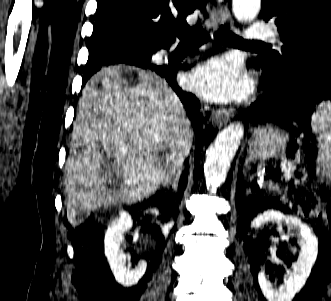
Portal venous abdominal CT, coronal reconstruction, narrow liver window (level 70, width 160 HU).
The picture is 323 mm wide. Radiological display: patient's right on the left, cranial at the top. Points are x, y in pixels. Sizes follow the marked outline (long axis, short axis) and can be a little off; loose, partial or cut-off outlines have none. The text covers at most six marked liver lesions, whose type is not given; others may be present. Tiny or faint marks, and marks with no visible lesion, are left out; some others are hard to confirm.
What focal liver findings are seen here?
There are at least five marked areas on this plane; they are parts of at least four liver lesions. (1a) Hypoattenuating, poorly enhancing part, in the right liver lobe, at (108, 161). (1b) Hypoattenuating, poorly enhancing part, mostly in the right hepatic lobe, at (161, 154). (2) 2.2 x 1.7 cm hypoattenuating lesion in the right liver lobe, abutting the liver capsule, at (131, 76). (3) Hypoattenuating lesion, 1.4 x 1.1 cm, in the right hepatic lobe, subcapsular, at (82, 215). (4) Hypoattenuating focal lesion, 0.7 cm, in the right liver lobe, at (97, 84). Lesion 4 is too small to characterize.
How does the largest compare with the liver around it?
Part 1a's attenuation is about 50 HU; the adjacent liver is about 80 HU.